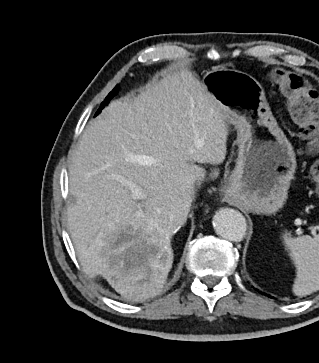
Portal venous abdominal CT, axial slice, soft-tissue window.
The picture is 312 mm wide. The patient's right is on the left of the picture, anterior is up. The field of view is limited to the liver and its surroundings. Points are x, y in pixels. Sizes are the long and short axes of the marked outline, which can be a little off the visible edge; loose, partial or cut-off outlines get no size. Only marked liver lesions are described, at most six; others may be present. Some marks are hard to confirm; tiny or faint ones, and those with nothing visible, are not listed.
- Findings: This slice shows two marked liver lesions. (1) 80 x 68 mm rounded hypoattenuating mass lesion in the right lobe, at (135, 256). (2) Hypoattenuating focal lesion, in the right liver lobe, at (73, 200).
- Appearance: Lesion 1 measures about 80 HU against about 105 HU in the liver around it. It shows heterogeneous contrast enhancement, from about 45 to 110 HU.
- Impression: Multiple liver lesions in the right lobe, up to 8.0 cm here.